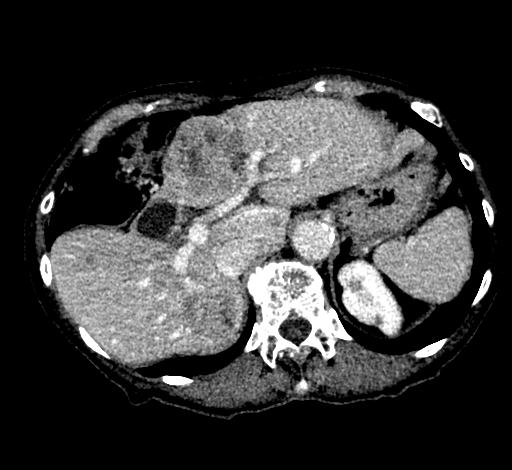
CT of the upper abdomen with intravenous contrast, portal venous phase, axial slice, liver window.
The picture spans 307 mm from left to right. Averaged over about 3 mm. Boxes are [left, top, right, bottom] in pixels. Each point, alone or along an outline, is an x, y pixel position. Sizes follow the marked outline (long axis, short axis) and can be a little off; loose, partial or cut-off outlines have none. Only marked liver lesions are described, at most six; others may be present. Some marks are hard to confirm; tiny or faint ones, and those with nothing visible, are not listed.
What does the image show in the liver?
Three marked liver lesions are seen on this slice. (1) 4.8 x 4.4 cm rounded hypoattenuating mass lesion in the liver, within [172, 118, 247, 195]. (2) Slightly hypoattenuating mass lesion, mainly in the right lobe, at (217, 316). (3) Hypoattenuating lesion in the right liver lobe, at (90, 258). It is larger on the slices below.
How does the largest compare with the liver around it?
Lesion 1 measures about 85 HU against about 110 HU in the liver around it.